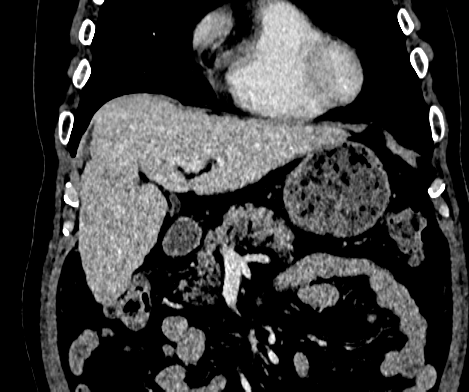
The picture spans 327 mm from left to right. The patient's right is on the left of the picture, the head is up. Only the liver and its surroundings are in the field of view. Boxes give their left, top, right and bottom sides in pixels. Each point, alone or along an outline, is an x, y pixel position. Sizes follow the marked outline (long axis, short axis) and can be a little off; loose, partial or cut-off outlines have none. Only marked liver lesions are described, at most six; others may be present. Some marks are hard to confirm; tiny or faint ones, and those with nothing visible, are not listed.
Portal venous CT of the liver, coronal reconstruction, liver window.
A mildly hypoattenuating lesion is seen in the right liver lobe. It measures about 80 HU against about 90 HU in the liver around it. It lies at (119, 178).